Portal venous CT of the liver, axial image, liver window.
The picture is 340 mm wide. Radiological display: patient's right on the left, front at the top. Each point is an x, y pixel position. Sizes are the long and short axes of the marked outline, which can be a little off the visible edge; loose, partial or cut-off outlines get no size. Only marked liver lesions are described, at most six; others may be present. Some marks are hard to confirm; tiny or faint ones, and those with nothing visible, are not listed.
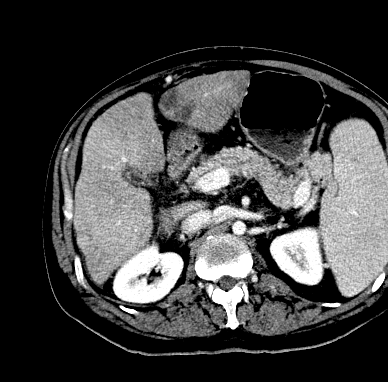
Findings: A hypoattenuating lesion is seen mainly in the left lobe. This slice passes near its lower end. It measures about 40 HU against about 65 HU in the liver around it. Position: (182, 110).
Summary: Hypoattenuating lesion mainly in the left lobe on this slice.